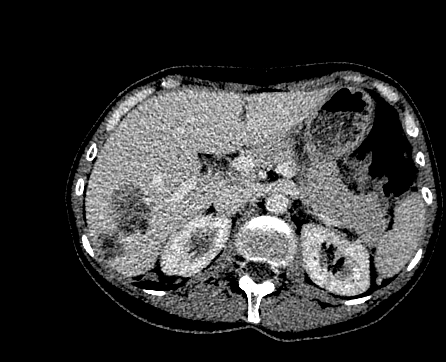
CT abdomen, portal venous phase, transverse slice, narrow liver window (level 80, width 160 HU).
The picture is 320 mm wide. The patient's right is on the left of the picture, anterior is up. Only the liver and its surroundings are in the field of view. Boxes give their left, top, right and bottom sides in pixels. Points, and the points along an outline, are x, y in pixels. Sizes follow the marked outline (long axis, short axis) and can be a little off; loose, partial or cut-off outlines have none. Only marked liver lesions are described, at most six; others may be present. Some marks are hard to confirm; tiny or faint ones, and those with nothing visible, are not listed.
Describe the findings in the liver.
This slice shows a lobulated poorly enhancing, hypoattenuating mass lesion in the right hepatic lobe, about 57 x 32 mm overall.
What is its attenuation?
It is hypoattenuating to the liver parenchyma by about 40 HU (60 versus 100 HU). It could be a cluster of lesions or two adjacent lesions that have merged.
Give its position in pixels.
Outline: (127, 184) (134, 184) (138, 186) (142, 191) (144, 199) (150, 209) (148, 225) (144, 231) (136, 231) (124, 234) (121, 237) (121, 252) (111, 257) (105, 257) (101, 255) (97, 250) (96, 238) (101, 232) (111, 231) (115, 228) (115, 224) (109, 210) (109, 198) (115, 190).